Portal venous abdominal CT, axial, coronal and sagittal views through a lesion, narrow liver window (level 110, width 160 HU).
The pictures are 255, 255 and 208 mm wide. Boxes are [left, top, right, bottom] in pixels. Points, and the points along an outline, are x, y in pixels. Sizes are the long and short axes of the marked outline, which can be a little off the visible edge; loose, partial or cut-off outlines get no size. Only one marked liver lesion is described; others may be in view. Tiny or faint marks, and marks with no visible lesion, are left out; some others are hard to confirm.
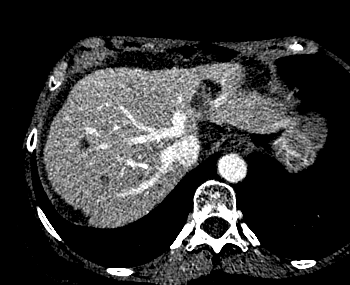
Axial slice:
Ovoid hypoattenuating lesion mostly in the left hepatic lobe, about 26 x 16 mm. It is hypoattenuating to the liver parenchyma by about 50 HU (70 versus 120 HU). It is partially enhancing, ranging from about 30 to 100 HU. Its edge follows 205,79 216,82 220,86 220,91 209,109 205,113 201,113 196,111 191,106 190,102 200,82.
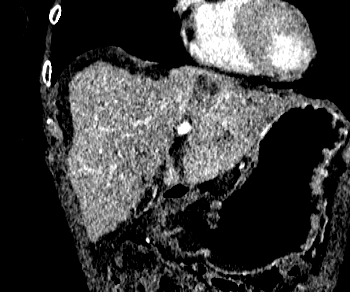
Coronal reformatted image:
24 x 18 mm. Its outline runs through 202,74 206,74 216,80 218,82 219,89 209,102 204,103 203,105 199,105 192,95 195,87 195,81 197,77.
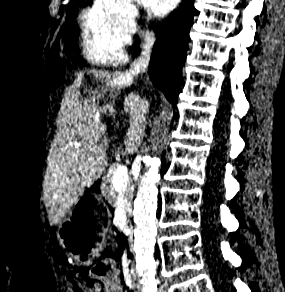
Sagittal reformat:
29 x 20 mm. Its edge follows 85,73 94,74 96,77 110,86 113,90 113,98 111,102 103,106 97,106 94,103 88,102 87,100 81,98 79,89 82,83 83,75.
Summary: The lesion spans 23 mm transverse, 26 mm anteroposterior and 25 mm craniocaudal, volume about 5.4 mL.